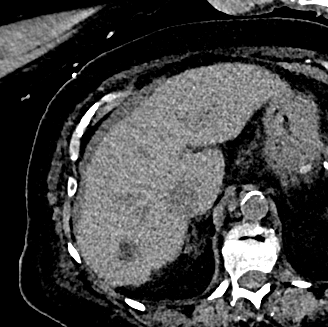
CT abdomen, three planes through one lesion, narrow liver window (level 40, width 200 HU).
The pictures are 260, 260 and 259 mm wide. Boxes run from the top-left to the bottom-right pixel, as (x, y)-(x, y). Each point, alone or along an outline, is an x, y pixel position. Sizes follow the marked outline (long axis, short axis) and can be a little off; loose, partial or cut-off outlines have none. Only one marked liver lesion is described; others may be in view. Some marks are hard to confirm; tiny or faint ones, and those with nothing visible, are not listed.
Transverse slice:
A rounded hypoattenuating lesion is seen in the right hepatic lobe, posteriorly; it measures about 18 x 17 mm on this slice. It measures about 10 HU against about 50 HU in the liver around it. Outline: (124, 241) (131, 241) (135, 243) (137, 246) (137, 252) (134, 259) (129, 262) (124, 262) (120, 260) (118, 257) (119, 244).
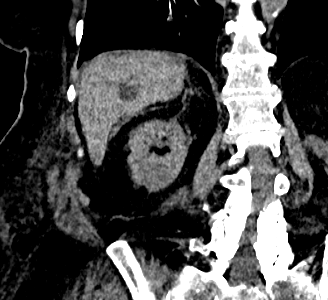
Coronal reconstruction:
18 x 17 mm. Outline: (125, 81) (135, 83) (138, 86) (136, 95) (131, 100) (122, 100) (118, 94) (118, 84) (120, 82).
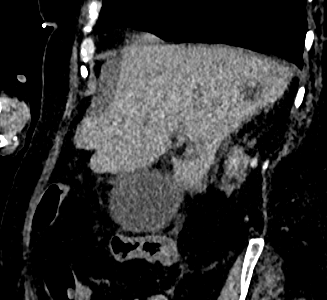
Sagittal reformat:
18 x 17 mm. Its edge follows (248, 81) (257, 81) (262, 86) (261, 94) (254, 101) (244, 99) (241, 94) (241, 87) (243, 83).
Summary: The lesion has a longest axial diameter of 19 mm over all slices, spans 17 mm from top to bottom and holds about 2.6 mL.